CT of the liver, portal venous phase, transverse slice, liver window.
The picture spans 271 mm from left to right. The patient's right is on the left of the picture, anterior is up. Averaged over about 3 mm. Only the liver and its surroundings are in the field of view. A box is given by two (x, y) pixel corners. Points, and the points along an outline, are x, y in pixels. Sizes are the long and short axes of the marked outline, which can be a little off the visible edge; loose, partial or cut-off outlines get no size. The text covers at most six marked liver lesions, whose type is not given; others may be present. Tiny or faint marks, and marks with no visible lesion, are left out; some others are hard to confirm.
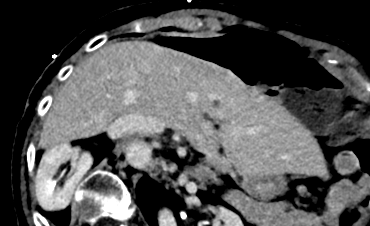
- Findings: Hypoattenuating focal lesion in the left liver lobe, about 5 mm. It is too small to characterize.
- Position: Its bounding box is (213, 101)-(218, 106).
- Impression: Hypoattenuating focal lesion, 5 mm, in the left liver lobe.